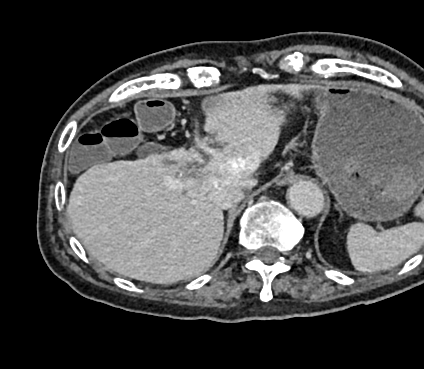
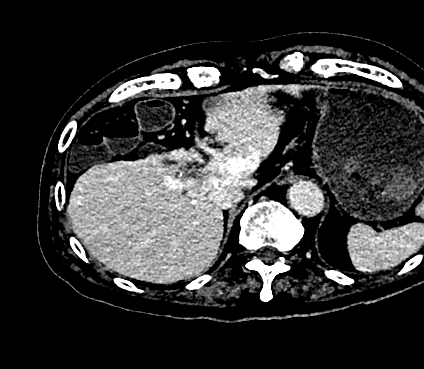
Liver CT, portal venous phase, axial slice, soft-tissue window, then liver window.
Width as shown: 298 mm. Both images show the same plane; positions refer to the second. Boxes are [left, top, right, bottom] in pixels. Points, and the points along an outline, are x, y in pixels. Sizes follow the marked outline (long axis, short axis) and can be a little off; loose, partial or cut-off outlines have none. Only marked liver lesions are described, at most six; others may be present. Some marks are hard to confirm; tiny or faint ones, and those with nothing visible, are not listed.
On this image: There is a hyperattenuating lesion in the liver. It is larger on the slices above. It measures about 145 HU against about 115 HU in the liver around it. Its attenuation is heterogeneous, from about 105 to 200 HU. Position: (235, 171).
Impression: Hyperattenuating lesion in the liver on this slice.